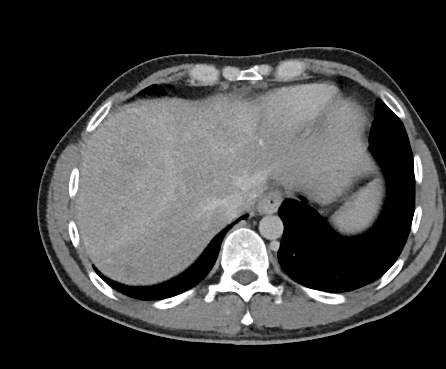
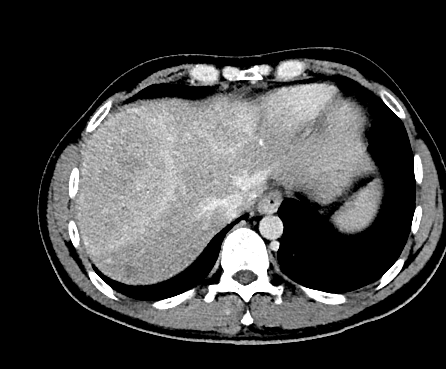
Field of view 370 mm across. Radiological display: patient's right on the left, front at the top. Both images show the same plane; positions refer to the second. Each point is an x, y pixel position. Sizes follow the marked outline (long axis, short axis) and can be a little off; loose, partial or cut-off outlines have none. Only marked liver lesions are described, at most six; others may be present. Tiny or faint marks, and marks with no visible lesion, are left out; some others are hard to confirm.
Portal venous liver CT, axial image, soft-tissue window, then liver window.
- Findings: An almost isoattenuating lesion is seen mainly in the right lobe; it measures about 126 by 72 mm on this slice.
- Appearance: Its attenuation is about 85 HU; the adjacent liver is about 80 HU.
- Impression: Almost isoattenuating lesion mainly in the right lobe, up to 12.6 cm here.